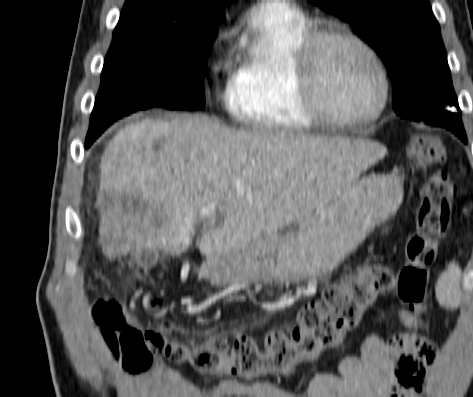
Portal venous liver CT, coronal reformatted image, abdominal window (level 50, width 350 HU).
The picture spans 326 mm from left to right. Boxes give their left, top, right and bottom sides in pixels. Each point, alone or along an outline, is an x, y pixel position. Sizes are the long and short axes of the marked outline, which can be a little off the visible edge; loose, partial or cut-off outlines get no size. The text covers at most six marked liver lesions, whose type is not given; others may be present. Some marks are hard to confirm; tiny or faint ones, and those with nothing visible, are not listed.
Description: There are three marked areas on this plane; they are parts of two liver lesions. (1a) Hypoattenuating part, mostly in the right hepatic lobe, at (129, 217). This plane passes near its edge. (2) Poorly enhancing, hypoattenuating lesion, 1.2 x 0.9 cm, in the liver, outline (157, 136) (163, 136) (165, 139) (165, 144) (162, 150) (158, 150) (156, 153) (156, 151) (153, 150) (152, 142) (153, 139) (157, 138). (1b) Hypoattenuating part, in the liver, at (146, 255). Only its margin lies in this plane. Part 1a's attenuation is about 55 HU; the adjacent liver is about 85 HU.
Impression: Multiple liver lesions. All are hypoattenuating to the liver.